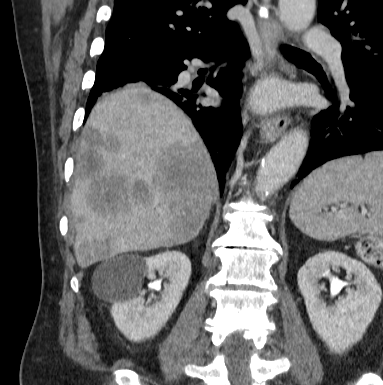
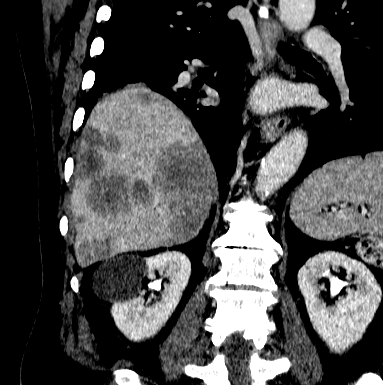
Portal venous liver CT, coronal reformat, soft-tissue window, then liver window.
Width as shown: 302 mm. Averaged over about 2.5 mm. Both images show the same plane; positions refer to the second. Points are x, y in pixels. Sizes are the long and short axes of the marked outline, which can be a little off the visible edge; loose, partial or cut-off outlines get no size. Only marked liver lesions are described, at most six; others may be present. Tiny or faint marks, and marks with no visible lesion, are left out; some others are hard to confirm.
- Findings: This plane shows three marked liver lesions. (1) Large hypoattenuating, poorly enhancing lesion, mostly in the right hepatic lobe, subcapsular, at (183, 174). (2) 29 by 17 mm ovoid hypoattenuating lesion in the right liver lobe, at (93, 250). (3) Hypoattenuating lesion in the right hepatic lobe, at (145, 97). This plane passes near its edge.
- Appearance: Lesion 1 measures about 60 HU against about 100 HU in the liver around it. Its outline is notched, as when neighboring lesions touch.
- Impression: Three liver lesions in the right lobe on this plane. All are hypoattenuating to the liver.